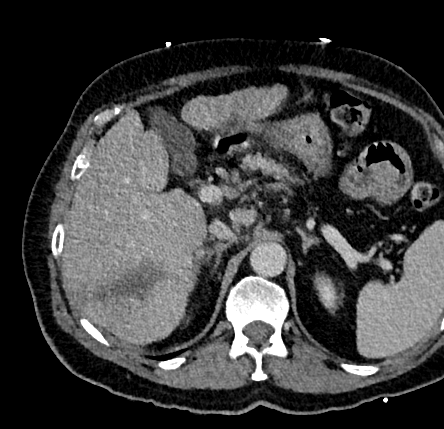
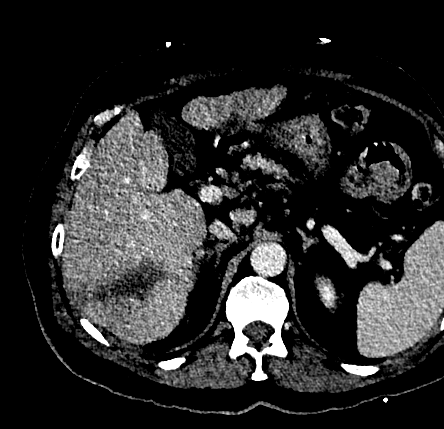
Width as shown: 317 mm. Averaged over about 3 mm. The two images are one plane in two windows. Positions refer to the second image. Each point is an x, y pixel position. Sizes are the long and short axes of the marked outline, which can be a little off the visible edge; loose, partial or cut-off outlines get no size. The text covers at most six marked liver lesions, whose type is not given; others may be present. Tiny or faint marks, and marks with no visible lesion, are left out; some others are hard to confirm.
CT abdomen, portal venous phase, axial image, soft-tissue window, then liver window.
On this image: There is a lobulated hypoattenuating, poorly enhancing lesion in the right lobe, measuring about 6.7 x 2.6 cm overall. Its attenuation is about 35 HU; the adjacent liver is about 80 HU. Its outline is notched, as when neighboring lesions touch.
Impression: Lobulated hypoattenuating, poorly enhancing lesion in the right lobe, up to 6.7 cm here.